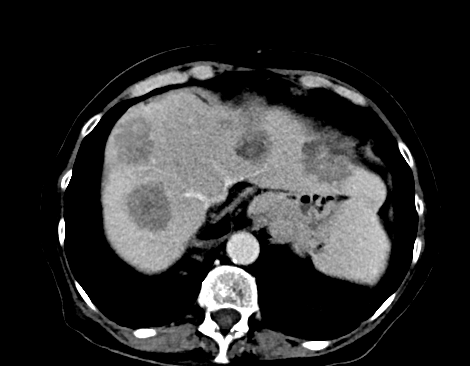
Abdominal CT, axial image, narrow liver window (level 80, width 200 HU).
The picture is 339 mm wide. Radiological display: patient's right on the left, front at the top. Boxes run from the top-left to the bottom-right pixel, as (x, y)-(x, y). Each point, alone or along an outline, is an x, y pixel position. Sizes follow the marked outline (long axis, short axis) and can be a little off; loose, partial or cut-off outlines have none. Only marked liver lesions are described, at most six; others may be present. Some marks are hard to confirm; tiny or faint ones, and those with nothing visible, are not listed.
Four marked liver lesions are seen on this slice. (1) Hypoattenuating mass, 40 x 37 mm, in the left lobe, outline (321, 136) (336, 136) (348, 139) (352, 142) (353, 160) (351, 173) (349, 176) (338, 183) (329, 184) (320, 182) (313, 176) (306, 173) (304, 170) (302, 152) (303, 145) (306, 142). (2) Hypoattenuating mass lesion, 37 x 32 mm, in the liver, outline (147, 183) (160, 184) (171, 204) (170, 220) (165, 228) (156, 231) (139, 227) (131, 219) (126, 206) (127, 195) (134, 188). (3) Hypoattenuating lesion, 36 x 30 mm, in the liver, outline (136, 117) (144, 119) (150, 125) (153, 147) (148, 160) (142, 164) (134, 166) (123, 163) (116, 158) (112, 147) (112, 139) (117, 127) (122, 122) (127, 119). (4) Hypoattenuating lesion in the left hepatic lobe, at (254, 144). Lesion 1 is hypoattenuating to the liver parenchyma by about 35 HU (70 versus 105 HU).